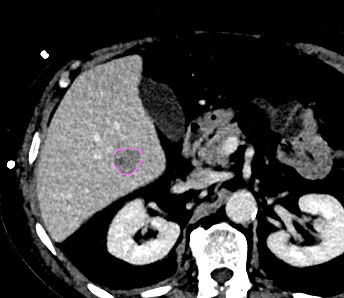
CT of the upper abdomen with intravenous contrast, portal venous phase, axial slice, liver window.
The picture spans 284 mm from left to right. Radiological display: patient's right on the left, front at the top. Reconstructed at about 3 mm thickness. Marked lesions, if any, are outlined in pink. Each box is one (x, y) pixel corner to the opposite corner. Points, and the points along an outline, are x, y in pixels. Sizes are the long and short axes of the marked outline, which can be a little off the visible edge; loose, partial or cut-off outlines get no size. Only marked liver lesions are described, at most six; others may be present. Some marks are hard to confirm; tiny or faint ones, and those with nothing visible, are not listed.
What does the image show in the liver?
This slice shows a round hypoattenuating lesion in the right liver lobe, about 23 by 20 mm.
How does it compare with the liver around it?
Its attenuation is about 75 HU; the adjacent liver is about 105 HU.